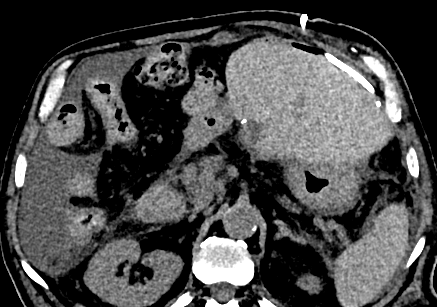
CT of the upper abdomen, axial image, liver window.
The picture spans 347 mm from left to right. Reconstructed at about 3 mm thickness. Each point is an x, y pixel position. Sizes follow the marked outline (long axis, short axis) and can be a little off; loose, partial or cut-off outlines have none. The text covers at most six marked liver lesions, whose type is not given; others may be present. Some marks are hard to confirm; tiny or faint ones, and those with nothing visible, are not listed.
{"findings": "This slice shows a lesion in the left hepatic lobe, about 17 by 12 mm.", "position": "(252, 130).", "impression": "Lesion in the left hepatic lobe, up to 1.7 cm here."}